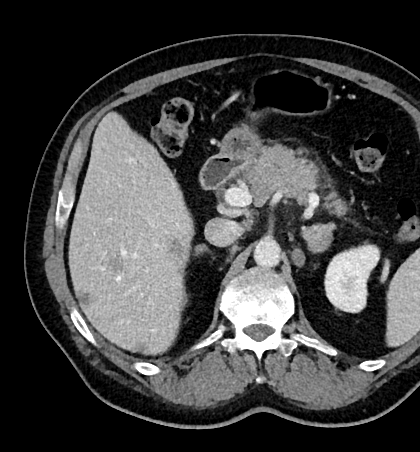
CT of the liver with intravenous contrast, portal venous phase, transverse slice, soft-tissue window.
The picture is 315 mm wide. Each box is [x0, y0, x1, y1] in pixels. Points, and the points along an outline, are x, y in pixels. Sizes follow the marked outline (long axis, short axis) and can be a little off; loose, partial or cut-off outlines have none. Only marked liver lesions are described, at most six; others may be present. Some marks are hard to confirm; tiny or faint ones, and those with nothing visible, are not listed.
Four marked liver lesions are seen on this slice. (1) Hypoattenuating lesion, 1.5 x 1.2 cm, in the right lobe, within [168, 239, 185, 257]. (2) Hypoattenuating lesion in the right hepatic lobe, at (116, 264). (3) Rounded hypoattenuating, poorly enhancing focal lesion, 1.1 x 1.0 cm, in the right hepatic lobe, toward the back, within [79, 293, 92, 305]. (4) 0.7 cm hypoattenuating focal lesion in the right hepatic lobe, posteriorly, abutting the liver capsule, within [136, 344, 145, 352]. Lesion 1's attenuation is about 75 HU; the adjacent liver is about 120 HU.